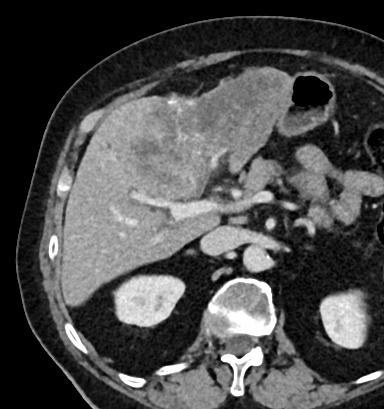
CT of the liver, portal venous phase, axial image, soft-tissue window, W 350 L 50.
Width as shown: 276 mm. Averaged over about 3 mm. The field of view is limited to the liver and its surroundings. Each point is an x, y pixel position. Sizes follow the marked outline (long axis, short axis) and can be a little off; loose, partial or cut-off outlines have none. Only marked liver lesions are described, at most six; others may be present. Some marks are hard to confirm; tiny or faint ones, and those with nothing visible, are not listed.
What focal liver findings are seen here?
There is a large hypoattenuating mass mainly in the left lobe.
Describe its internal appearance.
It measures about 55 HU against about 90 HU in the liver around it. It enhances only in part, measuring from about 30 to 90 HU. It could be a cluster of lesions or two adjacent lesions that have merged.
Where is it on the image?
It lies at (238, 114).